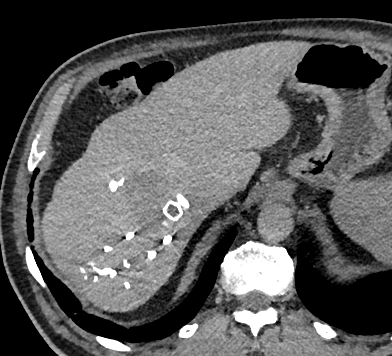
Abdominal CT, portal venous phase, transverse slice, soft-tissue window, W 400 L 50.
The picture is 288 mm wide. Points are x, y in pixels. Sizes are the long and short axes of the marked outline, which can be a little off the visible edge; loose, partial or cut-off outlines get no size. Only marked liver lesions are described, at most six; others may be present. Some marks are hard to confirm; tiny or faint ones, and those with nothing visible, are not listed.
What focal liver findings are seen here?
A hypoattenuating focal lesion is seen in the right liver lobe.
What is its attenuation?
Its attenuation is about 65 HU; the adjacent liver is about 90 HU.
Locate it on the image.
It lies at (145, 186).